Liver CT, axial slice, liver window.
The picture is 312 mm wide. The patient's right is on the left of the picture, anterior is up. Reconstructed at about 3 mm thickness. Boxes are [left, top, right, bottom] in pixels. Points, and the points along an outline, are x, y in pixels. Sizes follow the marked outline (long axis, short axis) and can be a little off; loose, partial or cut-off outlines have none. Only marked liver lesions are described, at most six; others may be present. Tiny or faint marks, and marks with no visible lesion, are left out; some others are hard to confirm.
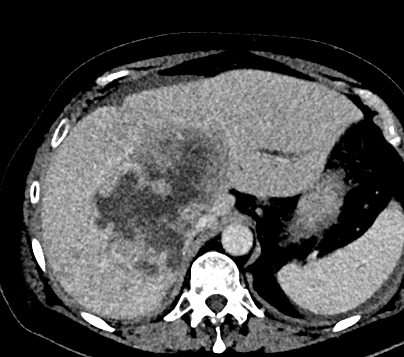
- Findings: This slice shows a hypoattenuating mass lesion in the liver, about 12.5 x 8.0 cm.
- Appearance: It measures about 45 HU against about 90 HU in the liver around it. Its attenuation is heterogeneous, from about 20 to 80 HU.
- Position: Its edge follows 164,125 219,131 229,165 227,179 215,201 194,220 184,244 181,267 150,276 135,267 135,259 109,227 97,226 93,197 107,192 119,175 140,170 132,155 149,129.
- Impression: Hypoattenuating mass lesion in the liver, up to 12.5 cm here.